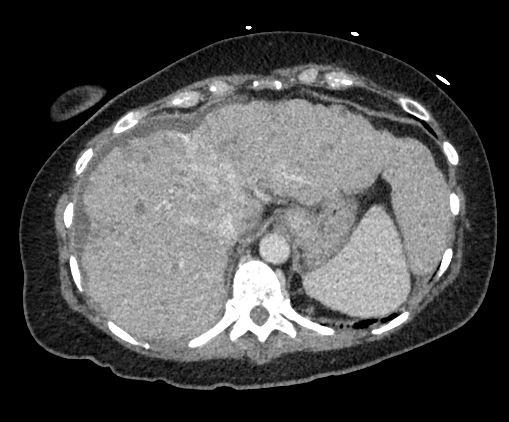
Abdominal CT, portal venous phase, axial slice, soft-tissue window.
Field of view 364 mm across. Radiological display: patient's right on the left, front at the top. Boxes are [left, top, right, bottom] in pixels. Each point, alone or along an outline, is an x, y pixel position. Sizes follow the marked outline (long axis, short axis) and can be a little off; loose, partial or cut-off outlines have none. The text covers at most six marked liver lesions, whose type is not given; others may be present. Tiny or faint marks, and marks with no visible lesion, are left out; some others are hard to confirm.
At least two marked liver lesions are seen on this slice. (1) Hypoattenuating lesion, 0.7 cm, in the right hepatic lobe, anteriorly, within [141, 154, 149, 162]. (2) Hypoattenuating lesion, 0.7 cm, in the right liver lobe, outline 138,204 142,204 143,211 140,212 136,210 135,208. At this size, lesion 2 is too small to characterize.